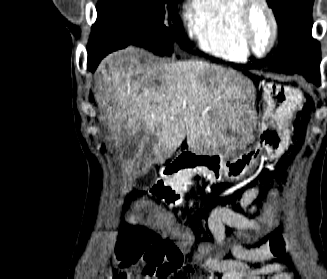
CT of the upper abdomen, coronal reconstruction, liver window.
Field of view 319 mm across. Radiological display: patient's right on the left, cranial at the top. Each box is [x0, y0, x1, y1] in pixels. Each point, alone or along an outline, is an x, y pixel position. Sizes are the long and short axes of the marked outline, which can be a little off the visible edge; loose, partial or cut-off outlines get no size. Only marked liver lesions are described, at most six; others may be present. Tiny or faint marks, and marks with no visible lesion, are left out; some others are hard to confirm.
There are at least six marked areas on this plane; they are parts of at least four liver lesions. (1a) Lobulated hypoattenuating part in the liver, at (135, 140). (2) Hypoattenuating lesion, in the left liver lobe, at (209, 77). (3) Hypoattenuating lesion, in the liver, at (154, 80). (1b) Slightly hypoattenuating part, in the liver, at (125, 60). (1c) Hypoattenuating part, 15 by 12 mm, in the liver, subcapsular, within [137, 51, 149, 65]. (4) Hypoattenuating lesion, in the left lobe, at (228, 131). Part 1a's attenuation is about 70 HU; the adjacent liver is about 105 HU. It may consist of adjoining lesions.